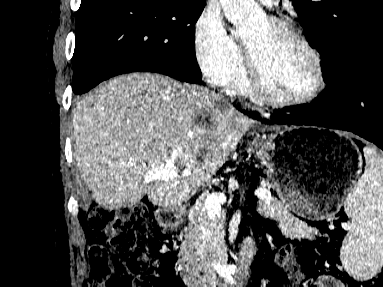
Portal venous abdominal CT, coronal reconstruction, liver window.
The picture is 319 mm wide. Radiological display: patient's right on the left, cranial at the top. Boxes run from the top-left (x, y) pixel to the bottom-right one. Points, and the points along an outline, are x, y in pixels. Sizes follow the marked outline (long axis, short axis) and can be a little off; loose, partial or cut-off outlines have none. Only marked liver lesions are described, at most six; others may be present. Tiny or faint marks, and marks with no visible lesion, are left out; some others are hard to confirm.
{"findings": "At least three marked liver lesions are seen on this plane. (1) Lobulated poorly enhancing, hypoattenuating mass, 36 by 21 mm overall, in the liver, outline 219,98 224,98 225,100 228,101 230,104 230,108 226,112 216,114 217,121 216,127 213,130 205,130 204,128 195,126 192,120 195,112 201,108 211,109 213,103. (2) 14 by 11 mm poorly enhancing, hypoattenuating focal lesion in the liver, within (196, 147) to (210, 162). (3) Hypoattenuating lesion, in the right liver lobe, at (90, 105).", "appearance": "Lesion 1 is hypoattenuating to the liver parenchyma by about 30 HU (60 versus 90 HU). It could be a cluster of lesions or two adjacent lesions that have merged.", "impression": "Multiple liver lesions, up to 3.6 cm here. All are hypoattenuating to the liver."}